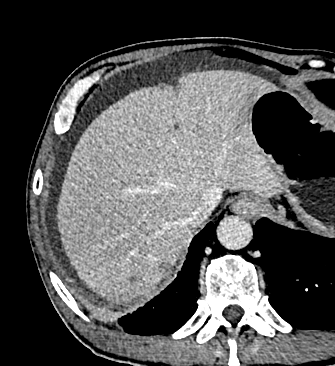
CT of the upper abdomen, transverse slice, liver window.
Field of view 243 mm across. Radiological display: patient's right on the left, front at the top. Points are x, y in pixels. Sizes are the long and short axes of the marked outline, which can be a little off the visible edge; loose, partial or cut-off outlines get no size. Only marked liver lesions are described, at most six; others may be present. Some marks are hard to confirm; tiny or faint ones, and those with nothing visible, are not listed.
Description: This slice shows at least three marked liver lesions. (1) Hypoattenuating lesion in the left lobe, at (175, 85). (2) Hypoattenuating lesion, 6 mm, in the right lobe, posteriorly, at (132, 279). (3) Hypoattenuating lesion, 4 mm, in the liver, at (176, 126). At this size, lesions 2 and 3 are too small to characterize.
IMPRESSION: Multiple liver lesions in both lobes. All are hypoattenuating to the liver.